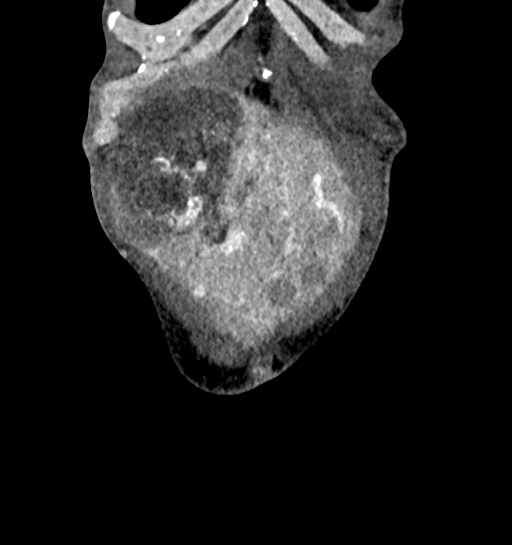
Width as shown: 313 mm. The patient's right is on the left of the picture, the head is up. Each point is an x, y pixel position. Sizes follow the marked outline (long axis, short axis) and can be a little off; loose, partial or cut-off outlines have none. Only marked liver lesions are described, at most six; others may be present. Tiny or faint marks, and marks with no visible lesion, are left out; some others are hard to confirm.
Portal venous liver CT, coronal reformatted image, liver window.
FINDINGS: There are at least four marked areas on this plane; they are parts of at least two liver lesions. (1a) Large lobulated hypoattenuating part in the liver, at (161, 171). (1b) Faintly hypoattenuating part, in the left liver lobe, at (272, 232). (1c) 20 x 19 mm round hypoattenuating part in the left lobe, at (313, 273). (2) Hypoattenuating lesion, in the left liver lobe, at (278, 296). Part 1a measures about 55 HU against about 105 HU in the liver around it. It enhances only in part, measuring from about 35 to 100 HU. It may consist of adjoining lesions.
IMPRESSION: Multiple liver lesions. All are hypoattenuating to the liver.